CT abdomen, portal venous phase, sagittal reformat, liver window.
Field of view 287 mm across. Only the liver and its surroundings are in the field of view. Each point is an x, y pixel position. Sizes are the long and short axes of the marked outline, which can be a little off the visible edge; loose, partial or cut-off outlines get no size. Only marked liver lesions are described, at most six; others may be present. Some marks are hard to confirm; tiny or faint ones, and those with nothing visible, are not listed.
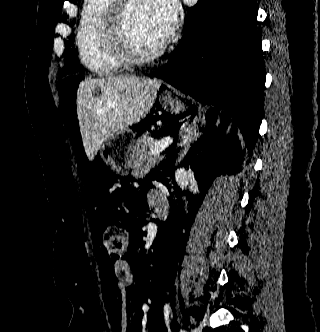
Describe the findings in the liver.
This plane shows a poorly enhancing, hypoattenuating lesion in the left hepatic lobe, about 11 by 9 mm.
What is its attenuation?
It measures about 60 HU against about 100 HU in the liver around it.
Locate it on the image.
It lies at (96, 91).